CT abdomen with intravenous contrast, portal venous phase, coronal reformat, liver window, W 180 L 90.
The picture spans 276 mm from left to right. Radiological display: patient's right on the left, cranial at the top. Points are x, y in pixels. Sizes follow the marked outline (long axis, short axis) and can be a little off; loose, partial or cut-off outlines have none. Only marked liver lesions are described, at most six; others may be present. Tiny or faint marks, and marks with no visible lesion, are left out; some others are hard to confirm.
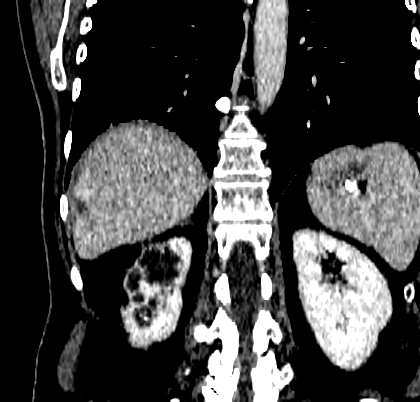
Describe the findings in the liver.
A hypoattenuating lesion is seen in the right lobe.
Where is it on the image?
It lies at (79, 208).